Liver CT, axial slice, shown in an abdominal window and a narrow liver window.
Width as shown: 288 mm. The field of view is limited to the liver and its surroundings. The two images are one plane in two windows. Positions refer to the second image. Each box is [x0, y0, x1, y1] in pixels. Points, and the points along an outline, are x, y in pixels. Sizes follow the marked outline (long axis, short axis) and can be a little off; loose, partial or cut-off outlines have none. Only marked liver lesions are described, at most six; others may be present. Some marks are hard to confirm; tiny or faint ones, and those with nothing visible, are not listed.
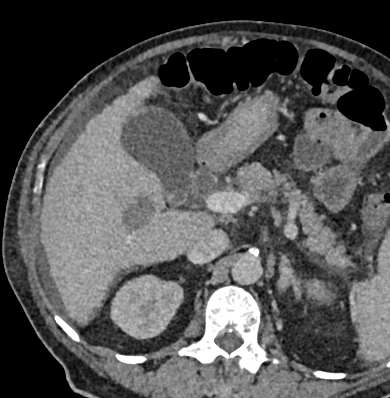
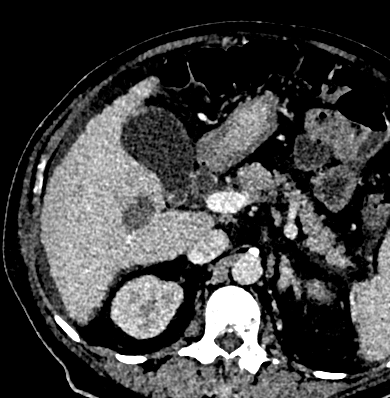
On this image: Ovoid hypoattenuating lesion mainly in the right lobe, about 3.0 x 2.2 cm. It is hypoattenuating to the liver parenchyma by about 45 HU (40 versus 85 HU). Location on the image: [122, 194, 155, 229].
IMPRESSION: Ovoid hypoattenuating lesion mainly in the right lobe, 3.0 cm on this slice.